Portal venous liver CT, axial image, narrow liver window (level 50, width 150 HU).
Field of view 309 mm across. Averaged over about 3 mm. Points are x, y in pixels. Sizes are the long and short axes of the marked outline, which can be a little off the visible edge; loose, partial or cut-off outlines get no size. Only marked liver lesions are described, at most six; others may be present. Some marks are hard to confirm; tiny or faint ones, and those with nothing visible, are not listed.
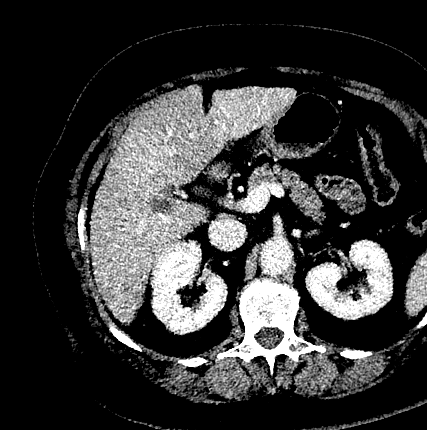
FINDINGS: This slice shows a hypoattenuating, poorly enhancing lesion in the right hepatic lobe, about 18 by 12 mm. It measures about 35 HU against about 80 HU in the liver around it.
Impression: Hypoattenuating, poorly enhancing lesion, 1.8 cm, in the right hepatic lobe.